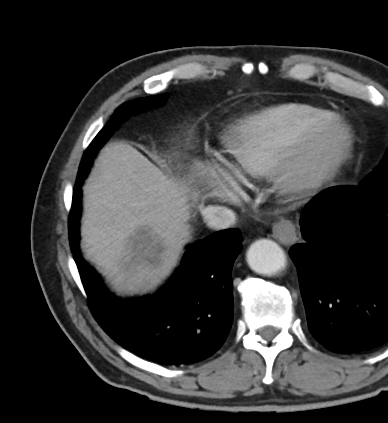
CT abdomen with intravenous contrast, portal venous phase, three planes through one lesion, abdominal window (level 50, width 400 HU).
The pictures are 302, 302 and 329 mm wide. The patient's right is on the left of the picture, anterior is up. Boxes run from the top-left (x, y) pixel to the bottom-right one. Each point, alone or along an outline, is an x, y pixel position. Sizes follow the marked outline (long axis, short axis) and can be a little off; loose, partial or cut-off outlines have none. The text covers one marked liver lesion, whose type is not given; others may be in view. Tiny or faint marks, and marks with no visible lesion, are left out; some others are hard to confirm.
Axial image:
A poorly enhancing, hypoattenuating lesion is seen in the right liver lobe. It measures about 40 HU against about 80 HU in the liver around it. Location on the image: (145, 246).
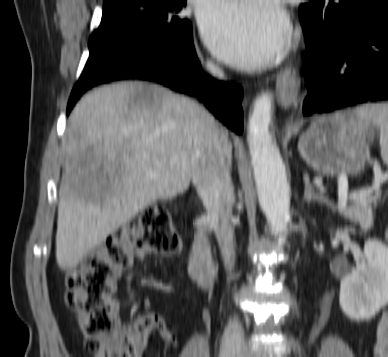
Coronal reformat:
3.3 x 2.8 cm. Its bounding box is (125, 84) to (164, 115).
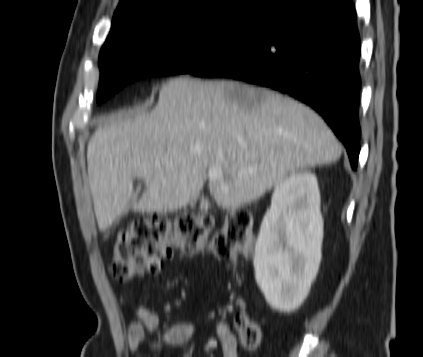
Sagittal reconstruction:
3.3 x 2.5 cm. Its bounding box is (224, 84) to (265, 115).
Conclusion: Poorly enhancing, hypoattenuating lesion in the right liver lobe.